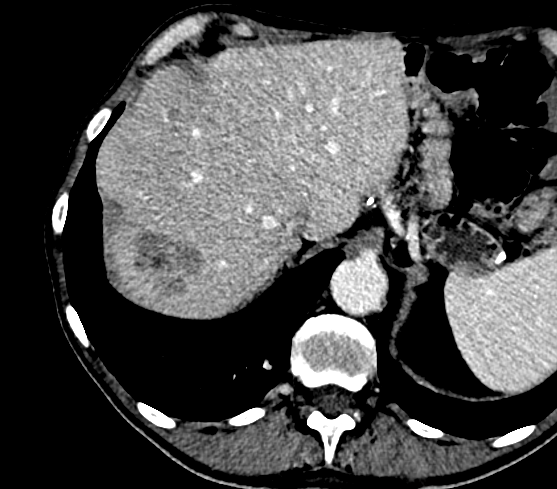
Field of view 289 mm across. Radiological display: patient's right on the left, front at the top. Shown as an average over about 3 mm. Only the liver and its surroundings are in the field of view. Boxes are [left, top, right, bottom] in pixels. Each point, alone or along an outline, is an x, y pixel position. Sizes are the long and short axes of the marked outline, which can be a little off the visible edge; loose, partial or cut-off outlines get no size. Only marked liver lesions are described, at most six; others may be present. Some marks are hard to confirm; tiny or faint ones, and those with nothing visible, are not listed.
Portal venous CT of the liver, transverse slice, liver window, W 160 L 80.
This slice shows a hypoattenuating mass in the right liver lobe, about 38 by 31 mm. It measures about 75 HU against about 95 HU in the liver around it. Its bounding box is [134, 231, 202, 295].